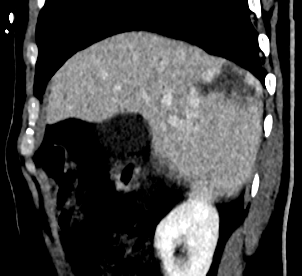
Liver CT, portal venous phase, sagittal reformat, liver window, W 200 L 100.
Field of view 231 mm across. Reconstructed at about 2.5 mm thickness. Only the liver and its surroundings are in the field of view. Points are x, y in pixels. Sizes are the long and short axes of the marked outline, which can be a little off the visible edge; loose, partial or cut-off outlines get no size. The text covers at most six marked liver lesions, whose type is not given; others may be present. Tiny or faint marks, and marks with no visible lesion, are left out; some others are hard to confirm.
Findings: Hypoattenuating, poorly enhancing lesion in the right hepatic lobe, posteriorly. Its attenuation is about 55 HU; the adjacent liver is about 115 HU. It could be a cluster of lesions or two adjacent lesions that have merged. It lies at (230, 82).
IMPRESSION: Hypoattenuating, poorly enhancing lesion in the right hepatic lobe on this plane.